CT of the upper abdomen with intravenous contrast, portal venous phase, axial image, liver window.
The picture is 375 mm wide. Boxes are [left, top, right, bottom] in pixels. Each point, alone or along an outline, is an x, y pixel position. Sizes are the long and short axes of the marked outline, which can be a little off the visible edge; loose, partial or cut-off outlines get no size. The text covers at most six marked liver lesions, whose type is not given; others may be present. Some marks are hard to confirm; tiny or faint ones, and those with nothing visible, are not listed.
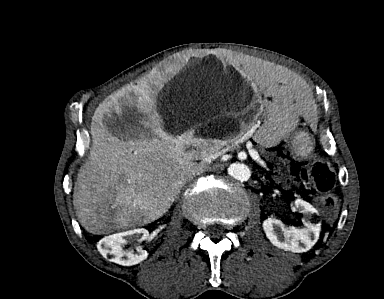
Four focal liver lesions are marked on this slice. (1) Large hypoattenuating mass, mostly in the left hepatic lobe, at (204, 93). (2) Hypoattenuating mass, 54 x 48 mm, mostly in the right hepatic lobe, outline 129,91 132,91 135,94 136,102 140,110 147,114 152,120 154,135 149,139 137,139 126,141 121,140 113,136 107,130 103,123 103,115 108,110 109,107 119,97 124,95. (3) Slightly hypoattenuating mass lesion, in the right hepatic lobe, at (107, 214). (4) Hypoattenuating lesion in the liver, at (188, 148). Lesion 1 is hypoattenuating to the liver parenchyma by about 60 HU (35 versus 95 HU). It is partially enhancing, ranging from about 25 to 90 HU.